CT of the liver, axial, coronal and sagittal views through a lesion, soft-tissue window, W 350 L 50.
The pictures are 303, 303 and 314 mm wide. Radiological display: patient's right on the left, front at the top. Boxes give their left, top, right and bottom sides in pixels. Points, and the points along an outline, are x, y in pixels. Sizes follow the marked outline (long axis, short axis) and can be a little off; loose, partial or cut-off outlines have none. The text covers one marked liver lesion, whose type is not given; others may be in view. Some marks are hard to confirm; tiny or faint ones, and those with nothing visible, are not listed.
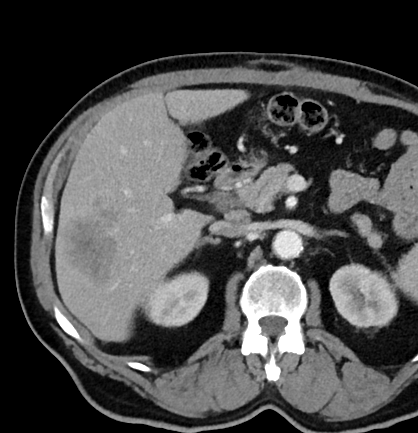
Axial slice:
There is a hypoattenuating lesion in the right liver lobe, measuring about 62 by 40 mm. Its attenuation is about 60 HU; the adjacent liver is about 90 HU. Position: left=62, top=199, right=117, bottom=284.
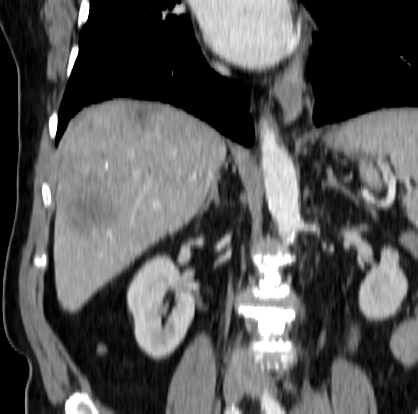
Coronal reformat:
Location on the image: (87, 209).
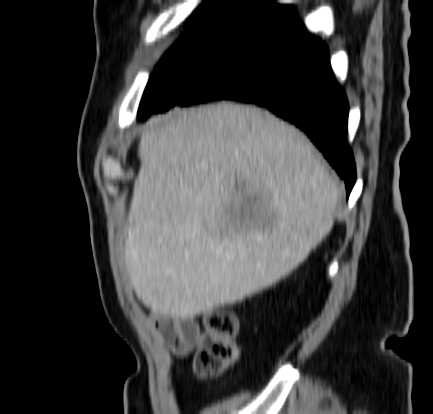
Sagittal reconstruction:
58 by 48 mm. Location on the image: left=203, top=173, right=281, bottom=237.
Conclusion: Hypoattenuating lesion in the right liver lobe.